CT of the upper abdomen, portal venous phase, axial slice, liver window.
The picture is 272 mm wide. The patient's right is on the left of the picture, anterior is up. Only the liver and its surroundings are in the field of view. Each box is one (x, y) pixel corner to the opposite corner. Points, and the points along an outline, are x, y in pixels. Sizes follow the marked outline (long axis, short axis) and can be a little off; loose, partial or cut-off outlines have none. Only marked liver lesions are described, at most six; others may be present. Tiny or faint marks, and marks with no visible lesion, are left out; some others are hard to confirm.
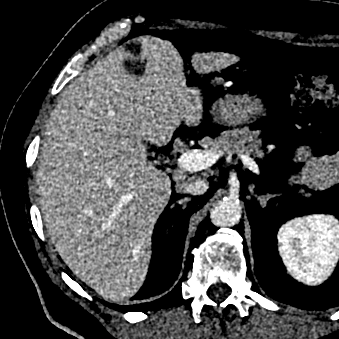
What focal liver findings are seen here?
One marked liver lesion appears as two separate parts on this slice. (1a) 19 by 12 mm oval hypoattenuating part in the liver, outline 125,58 130,58 134,63 136,61 142,61 145,64 144,71 140,74 128,73 123,68 123,60. (1b) Oval hypoattenuating part, 15 by 11 mm, in the liver, outline 129,42 137,42 142,47 141,53 138,55 135,55 133,53 128,54 125,51 125,46.
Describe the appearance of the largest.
Part 1a is hypoattenuating to the liver parenchyma by about 70 HU (30 versus 100 HU). It is well defined.